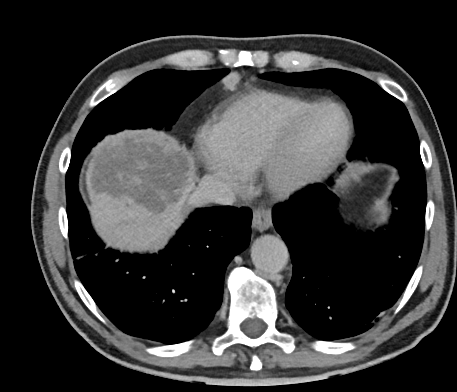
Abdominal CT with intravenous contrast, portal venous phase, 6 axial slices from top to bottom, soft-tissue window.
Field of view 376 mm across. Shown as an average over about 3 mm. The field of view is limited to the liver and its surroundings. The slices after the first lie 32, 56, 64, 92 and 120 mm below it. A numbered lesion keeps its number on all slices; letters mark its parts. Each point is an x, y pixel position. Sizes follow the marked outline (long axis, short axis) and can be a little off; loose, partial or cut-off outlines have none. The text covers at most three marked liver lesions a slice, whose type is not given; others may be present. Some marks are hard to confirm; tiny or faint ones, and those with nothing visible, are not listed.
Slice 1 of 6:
(1) A large round poorly enhancing, hypoattenuating mass lesion is seen mostly in the right hepatic lobe, subcapsular. It is larger on the slices below. It measures about 45 HU against about 90 HU in the liver around it. Position: (128, 167).
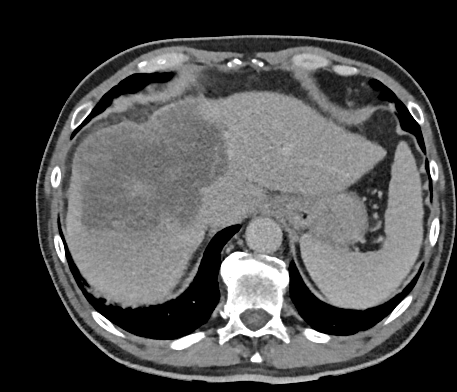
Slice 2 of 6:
(1) Hypoattenuating, poorly enhancing lesion mostly in the right hepatic lobe, about 14.0 x 10.2 cm. It measures about 35 HU against about 80 HU in the liver around it.
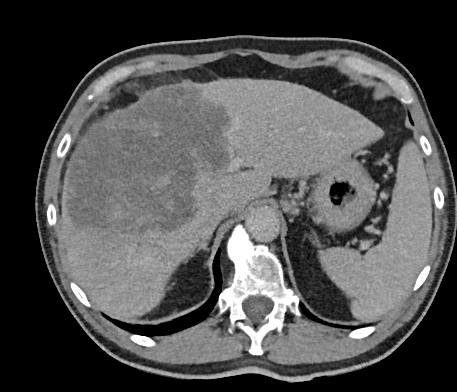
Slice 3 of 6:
(1) This slice shows a poorly enhancing, hypoattenuating lesion mostly in the right hepatic lobe, about 15.6 x 10.8 cm. Its attenuation is about 35 HU; the adjacent liver is about 80 HU.
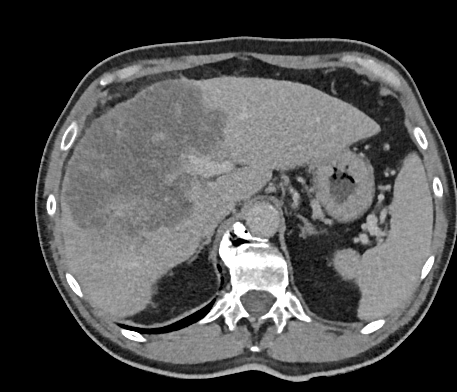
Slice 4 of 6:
(1) A hypoattenuating, poorly enhancing mass lesion is seen mainly in the right lobe; it measures about 15.2 x 10.8 cm on this slice. It measures about 35 HU against about 80 HU in the liver around it.
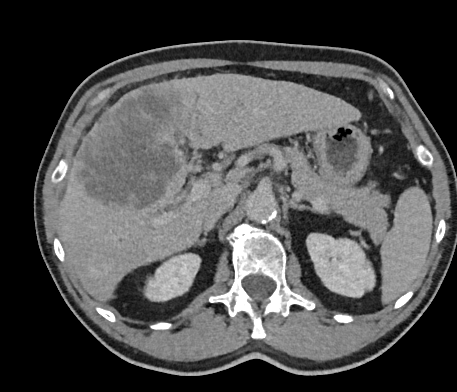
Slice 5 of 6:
(1) This slice shows a hypoattenuating, poorly enhancing mass mainly in the right lobe, about 11.2 x 7.7 cm. It is hypoattenuating to the liver parenchyma by about 45 HU (35 versus 80 HU).
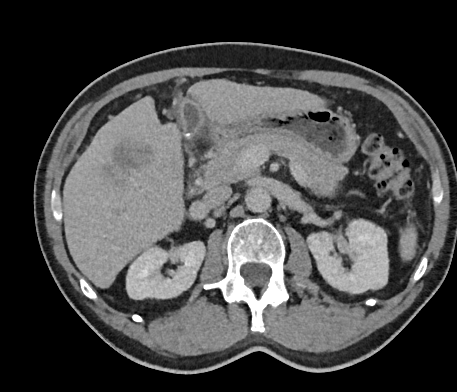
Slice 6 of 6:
(1) Lobulated poorly enhancing, hypoattenuating lesion in the right hepatic lobe. This slice passes near its lower end. Its attenuation is about 50 HU; the adjacent liver is about 90 HU. It could be a cluster of lesions or two adjacent lesions that have merged. It lies at (126, 155).
Summary: The scan holds one marked liver lesion in the right lobe.